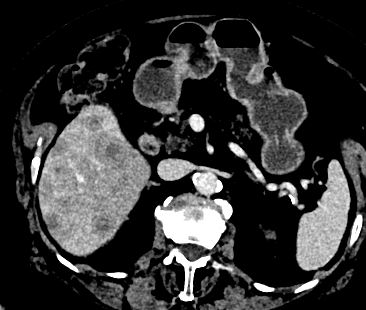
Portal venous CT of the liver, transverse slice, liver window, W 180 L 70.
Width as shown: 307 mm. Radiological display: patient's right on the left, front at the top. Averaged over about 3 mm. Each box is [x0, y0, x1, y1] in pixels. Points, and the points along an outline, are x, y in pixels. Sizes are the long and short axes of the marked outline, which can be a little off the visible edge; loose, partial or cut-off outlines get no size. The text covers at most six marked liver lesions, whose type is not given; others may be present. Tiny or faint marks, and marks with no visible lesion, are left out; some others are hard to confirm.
On this image: This slice shows four marked liver lesions. (1) Lobulated hypoattenuating lesion, mainly in the right lobe, at (110, 151). (2) Rounded hypoattenuating lesion, 20 x 18 mm, in the right lobe, toward the back, outline 97,215 105,215 111,218 114,222 113,230 104,236 96,233 93,229 93,219. (3) Hypoattenuating lesion, 15 x 12 mm, in the right hepatic lobe, toward the back, subcapsular, outline 52,213 57,216 60,223 59,227 55,230 51,230 46,223 46,216. (4) 9 x 6 mm hypoattenuating focal lesion in the right liver lobe, outline 60,141 63,143 63,146 61,149 57,150 56,146. Lesion 1's attenuation is about 75 HU; the adjacent liver is about 95 HU. It could be a cluster of lesions or two adjacent lesions that have merged.
Summary: Multiple liver lesions in the right lobe. All are hypoattenuating to the liver.